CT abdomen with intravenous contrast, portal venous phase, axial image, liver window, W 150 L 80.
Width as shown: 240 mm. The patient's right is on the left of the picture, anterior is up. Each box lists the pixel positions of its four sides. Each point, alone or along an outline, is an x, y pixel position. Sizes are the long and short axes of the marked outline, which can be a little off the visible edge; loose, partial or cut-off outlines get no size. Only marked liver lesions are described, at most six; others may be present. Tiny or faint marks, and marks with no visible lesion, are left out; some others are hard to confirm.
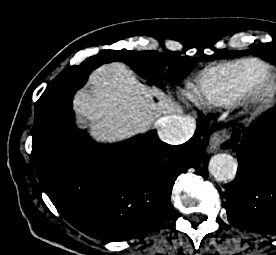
A hypoattenuating focal lesion is seen in the liver; it measures about 0.6 x 0.4 cm on this slice. Its bounding box is left=153, top=97, right=158, bottom=102.